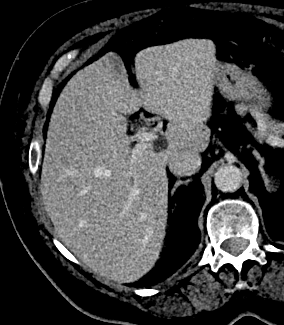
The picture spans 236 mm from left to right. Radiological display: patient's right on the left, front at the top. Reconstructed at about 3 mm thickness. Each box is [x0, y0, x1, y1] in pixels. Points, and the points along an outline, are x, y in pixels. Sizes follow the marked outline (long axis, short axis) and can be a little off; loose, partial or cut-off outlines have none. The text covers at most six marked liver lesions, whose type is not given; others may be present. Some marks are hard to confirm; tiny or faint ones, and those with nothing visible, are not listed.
Abdominal CT, axial slice, narrow liver window (level 70, width 200 HU).
Two marked liver lesions are seen on this slice. (1) Oval hypoattenuating lesion, 18 x 11 mm, in the right liver lobe, toward the front, subcapsular, within [107, 55, 122, 74]. (2) 14 x 11 mm hypoattenuating focal lesion in the liver, within [152, 138, 167, 152]. Lesion 1 is hypoattenuating to the liver parenchyma by about 25 HU (50 versus 75 HU).